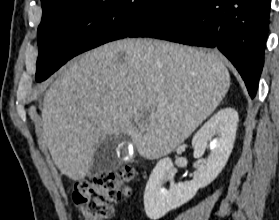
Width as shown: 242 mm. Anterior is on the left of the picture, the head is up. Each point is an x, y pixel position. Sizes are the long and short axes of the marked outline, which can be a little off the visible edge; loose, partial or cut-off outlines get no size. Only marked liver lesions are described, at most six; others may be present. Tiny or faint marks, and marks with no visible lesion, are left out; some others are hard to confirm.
CT abdomen, sagittal reconstruction, abdominal window (level 60, width 360 HU).
{"findings": "This plane shows two marked liver lesions. (1) Hypoattenuating lesion, in the right lobe, at (142, 119). (2) 11 by 10 mm round hypoattenuating focal lesion in the liver, at (121, 56).", "appearance": "Lesion 1 measures about 55 HU against about 85 HU in the liver around it.", "impression": "Two liver lesions on this plane."}